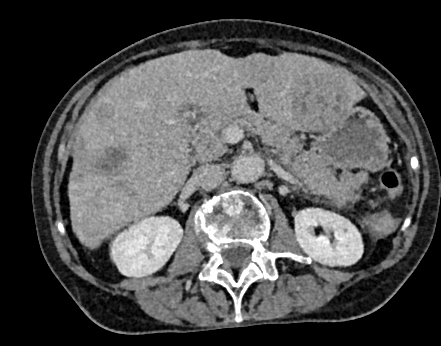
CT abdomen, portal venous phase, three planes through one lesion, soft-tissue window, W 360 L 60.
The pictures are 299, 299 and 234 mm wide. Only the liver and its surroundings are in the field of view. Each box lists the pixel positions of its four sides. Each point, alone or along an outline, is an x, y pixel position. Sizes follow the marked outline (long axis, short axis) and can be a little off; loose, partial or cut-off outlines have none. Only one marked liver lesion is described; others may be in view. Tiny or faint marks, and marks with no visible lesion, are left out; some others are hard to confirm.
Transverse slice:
There is a slightly hypoattenuating lesion in the left hepatic lobe, measuring about 4.4 x 4.1 cm. It is hypoattenuating to the liver parenchyma by about 15 HU (75 versus 90 HU). Its edge follows (329, 72) (339, 73) (344, 80) (348, 102) (341, 123) (329, 130) (309, 129) (303, 127) (296, 121) (293, 115) (291, 108) (292, 89) (296, 82) (307, 74).
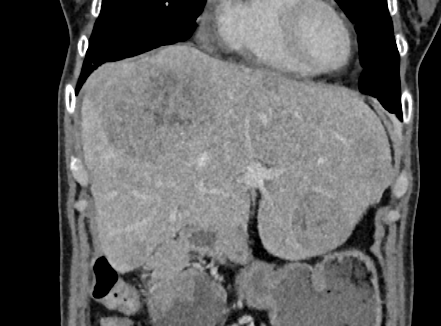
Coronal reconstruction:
4.1 x 3.9 cm. Outline: (309, 192) (322, 193) (323, 195) (334, 199) (340, 205) (346, 217) (348, 223) (347, 234) (342, 240) (330, 245) (329, 247) (302, 247) (296, 241) (293, 234) (292, 218) (295, 208) (300, 198).
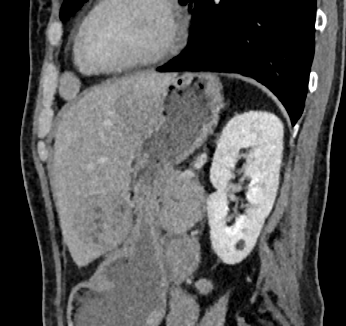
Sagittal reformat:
4.1 x 3.8 cm. Its outline runs through (106, 192) (117, 193) (127, 202) (130, 223) (124, 240) (117, 242) (110, 247) (102, 248) (97, 247) (90, 242) (82, 241) (76, 234) (72, 224) (75, 208) (82, 199) (86, 198) (87, 196).
Impression: The lesion has a longest axial diameter of 44 mm over all slices, spans 40 mm from top to bottom and holds about 33 mL.